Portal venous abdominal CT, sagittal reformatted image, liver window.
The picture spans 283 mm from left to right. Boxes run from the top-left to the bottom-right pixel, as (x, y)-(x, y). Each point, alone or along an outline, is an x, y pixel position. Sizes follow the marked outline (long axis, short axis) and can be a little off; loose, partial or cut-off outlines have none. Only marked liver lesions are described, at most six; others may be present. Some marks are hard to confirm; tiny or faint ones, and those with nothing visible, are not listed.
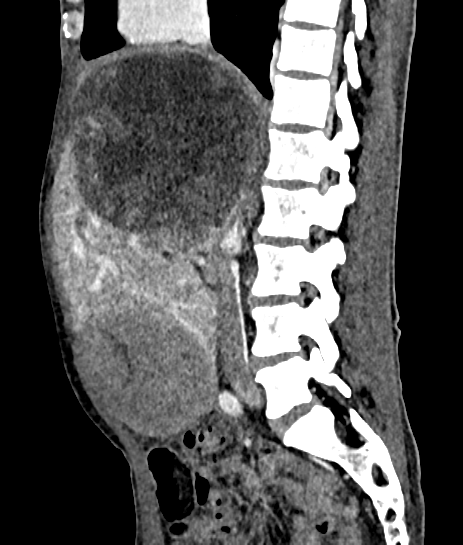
FINDINGS: Three marked liver lesions are seen on this plane. (1) Large poorly enhancing, hypoattenuating mass lesion, in the liver, at (160, 134). (2) Large hypoattenuating mass lesion in the liver, at (152, 374). (3) Hypoattenuating lesion, in the liver, at (188, 291). This plane passes near its edge. Lesion 1 is hypoattenuating to the liver parenchyma by about 55 HU (40 versus 95 HU).
Impression: Multiple liver lesions. All are hypoattenuating to the liver.